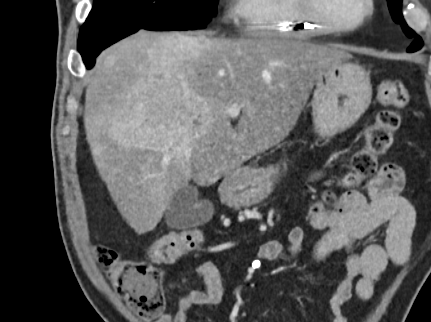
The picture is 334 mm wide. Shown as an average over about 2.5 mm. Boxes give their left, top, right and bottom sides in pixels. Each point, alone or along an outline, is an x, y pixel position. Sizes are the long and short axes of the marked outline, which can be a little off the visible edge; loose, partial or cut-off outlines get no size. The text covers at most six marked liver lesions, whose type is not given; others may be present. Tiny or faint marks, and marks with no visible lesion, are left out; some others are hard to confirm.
Liver CT, coronal reformat, soft-tissue window, W 400 L 40.
At least four marked liver lesions are seen on this plane. (1) Lobulated mass lesion, in the left hepatic lobe, at (204, 74). (2) Mass lesion, in the liver, at (162, 103). (3) Lesion, 0.7 x 0.5 cm, in the left hepatic lobe, within left=193, top=120, right=200, bottom=125. (4) 0.5 cm hyperattenuating focal lesion in the right hepatic lobe, within left=94, top=147, right=100, bottom=154. At this size, lesions 3 and 4 are too small to characterize. Lesion 1 may consist of adjoining lesions.